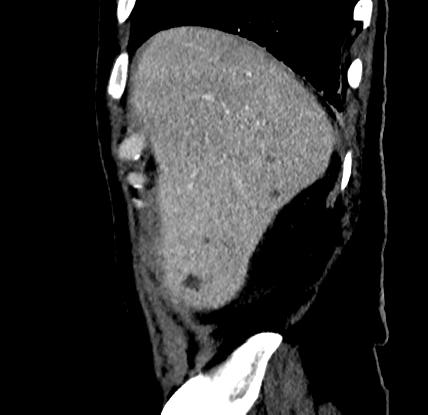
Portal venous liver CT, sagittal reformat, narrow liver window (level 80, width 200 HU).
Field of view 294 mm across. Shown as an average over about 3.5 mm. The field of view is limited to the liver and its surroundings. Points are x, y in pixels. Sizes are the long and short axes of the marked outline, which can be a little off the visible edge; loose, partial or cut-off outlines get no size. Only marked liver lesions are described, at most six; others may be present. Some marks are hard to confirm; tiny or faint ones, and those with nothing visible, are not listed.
Findings: Four marked liver lesions are seen on this plane. (1) 13 by 11 mm hypoattenuating focal lesion in the right liver lobe, at (192, 281). (2) 6 mm hypoattenuating lesion in the right lobe, posteriorly, at (275, 194). (3) Hypoattenuating focal lesion, 5 mm, in the right lobe, at (206, 240). (4) 5 by 3 mm hypoattenuating lesion in the right lobe, posteriorly, at (269, 158). At this size, lesions 2, 3 and 4 are too small to characterize. Lesion 1 is hypoattenuating to the liver parenchyma by about 55 HU (35 versus 90 HU). It is well defined.
Conclusion: Multiple liver lesions in the right lobe, up to 1.3 cm here. All are hypoattenuating to the liver.